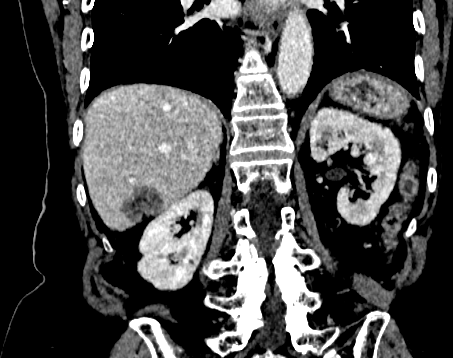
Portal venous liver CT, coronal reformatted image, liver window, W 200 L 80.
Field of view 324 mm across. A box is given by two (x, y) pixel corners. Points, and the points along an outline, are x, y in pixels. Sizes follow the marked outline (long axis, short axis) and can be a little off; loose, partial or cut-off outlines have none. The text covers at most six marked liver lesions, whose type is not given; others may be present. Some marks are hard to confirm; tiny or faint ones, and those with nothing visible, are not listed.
An ovoid hypoattenuating lesion is seen in the right hepatic lobe; it measures about 31 x 23 mm on this plane. It measures about 50 HU against about 110 HU in the liver around it. It is partially enhancing, ranging from about 15 to 70 HU. Location on the image: (121, 186)-(162, 220).